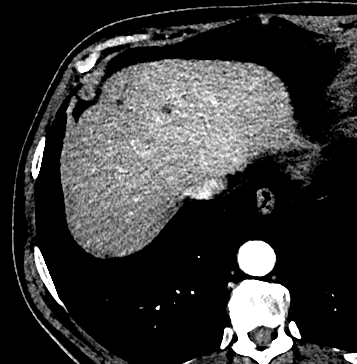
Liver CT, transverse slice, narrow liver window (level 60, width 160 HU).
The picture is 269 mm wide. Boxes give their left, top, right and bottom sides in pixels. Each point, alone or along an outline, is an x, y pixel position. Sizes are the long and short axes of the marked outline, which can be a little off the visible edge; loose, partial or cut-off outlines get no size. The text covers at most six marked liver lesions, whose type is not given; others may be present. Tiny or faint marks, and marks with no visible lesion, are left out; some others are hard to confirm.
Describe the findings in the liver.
Two focal liver lesions are marked on this slice. (1) Hypoattenuating lesion, 7 mm, in the liver, within left=162, top=105, right=170, bottom=113. (2) Hypoattenuating lesion, 6 mm, in the right hepatic lobe, anteriorly, within left=116, top=99, right=123, bottom=105. Both are too small to characterize.